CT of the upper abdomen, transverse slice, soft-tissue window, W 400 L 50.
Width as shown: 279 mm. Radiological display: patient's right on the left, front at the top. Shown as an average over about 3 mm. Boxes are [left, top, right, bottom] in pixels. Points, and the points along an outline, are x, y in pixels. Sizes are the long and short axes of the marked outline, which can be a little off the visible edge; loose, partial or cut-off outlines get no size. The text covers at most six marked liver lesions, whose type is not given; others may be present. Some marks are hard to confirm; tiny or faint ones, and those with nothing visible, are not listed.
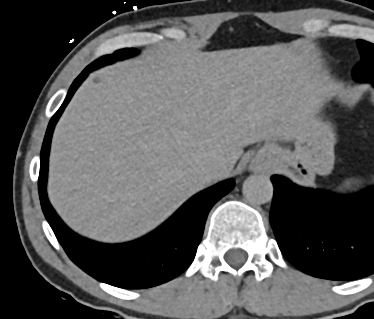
Hypoattenuating lesion in the right lobe, anteriorly, about 7 mm. At this size it is too small to characterize. It lies within [92, 76, 100, 83].